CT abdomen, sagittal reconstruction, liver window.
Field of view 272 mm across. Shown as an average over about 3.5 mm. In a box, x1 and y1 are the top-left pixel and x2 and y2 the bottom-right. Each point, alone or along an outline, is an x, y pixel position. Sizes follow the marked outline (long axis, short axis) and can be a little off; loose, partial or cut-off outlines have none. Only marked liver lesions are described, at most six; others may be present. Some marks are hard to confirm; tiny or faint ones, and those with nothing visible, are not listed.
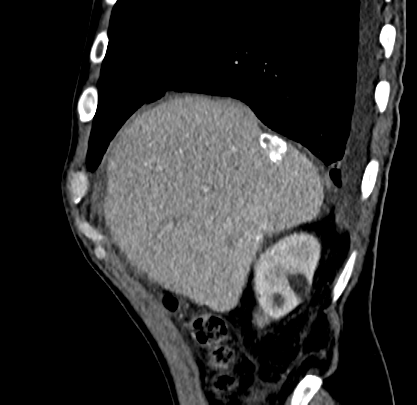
On this image: Rounded hyperattenuating focal lesion in the right hepatic lobe, posteriorly, subcapsular, about 19 by 17 mm. It measures about 150 HU against about 80 HU in the liver around it. Location on the image: x1=260 y1=133 x2=286 y2=160.
Conclusion: Rounded hyperattenuating focal lesion in the right hepatic lobe, up to 1.9 cm here.